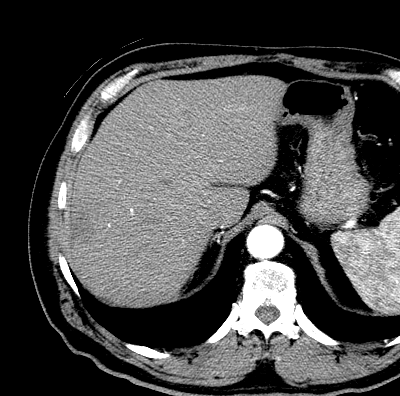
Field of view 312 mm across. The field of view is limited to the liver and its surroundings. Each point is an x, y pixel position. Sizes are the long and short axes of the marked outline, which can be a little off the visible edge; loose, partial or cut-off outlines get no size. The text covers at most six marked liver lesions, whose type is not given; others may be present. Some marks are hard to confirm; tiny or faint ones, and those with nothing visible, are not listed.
CT of the liver, transverse slice, liver window, W 200 L 40.
A slightly hypoattenuating lesion is seen in the right hepatic lobe. This slice passes near its upper end. It is hypoattenuating to the liver parenchyma by about 10 HU (45 versus 55 HU). Position: (82, 226).